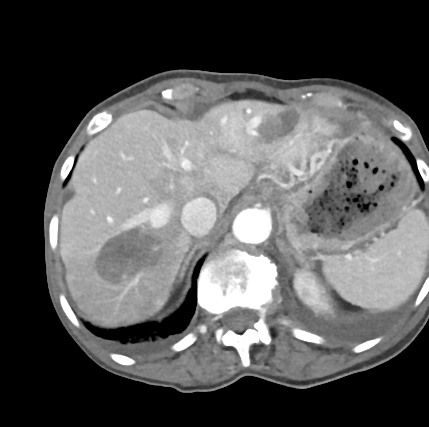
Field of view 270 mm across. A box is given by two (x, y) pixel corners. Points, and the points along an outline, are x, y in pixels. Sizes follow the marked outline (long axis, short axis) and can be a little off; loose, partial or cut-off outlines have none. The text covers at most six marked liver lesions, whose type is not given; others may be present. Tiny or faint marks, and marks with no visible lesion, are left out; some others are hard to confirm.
CT of the liver, axial slice, soft-tissue window.
On this image: This slice shows two marked liver lesions. (1) Ovoid hypoattenuating lesion, 44 x 28 mm, in the right liver lobe, within (95, 228)-(161, 283). (2) 27 x 16 mm ovoid hypoattenuating focal lesion in the left hepatic lobe, within (259, 110)-(297, 141). Lesion 1 measures about 50 HU against about 110 HU in the liver around it. It is well circumscribed.
Conclusion: Multiple liver lesions in both lobes, up to 4.4 cm here.